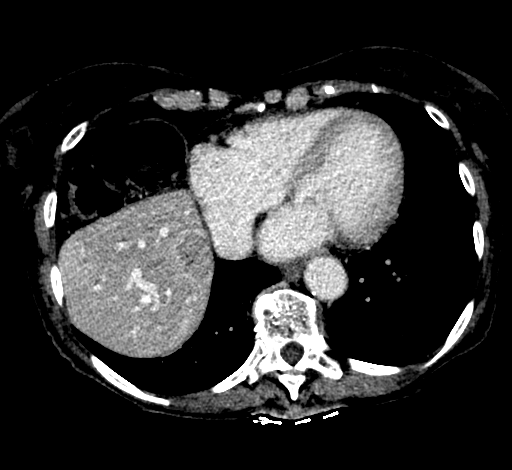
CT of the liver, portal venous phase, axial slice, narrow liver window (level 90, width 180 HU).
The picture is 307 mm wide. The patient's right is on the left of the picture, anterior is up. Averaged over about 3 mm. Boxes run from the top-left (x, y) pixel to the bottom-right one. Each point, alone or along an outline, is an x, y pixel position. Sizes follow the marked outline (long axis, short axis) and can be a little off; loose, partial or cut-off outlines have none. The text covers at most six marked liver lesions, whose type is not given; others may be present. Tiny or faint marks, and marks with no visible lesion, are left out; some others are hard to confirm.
Findings: A faintly hypoattenuating lesion is seen in the right liver lobe. It measures about 90 HU against about 105 HU in the liver around it. It lies at (196, 257).
Conclusion: Faintly hypoattenuating lesion in the right liver lobe on this slice.